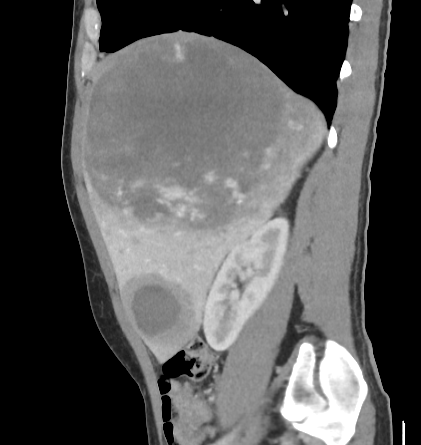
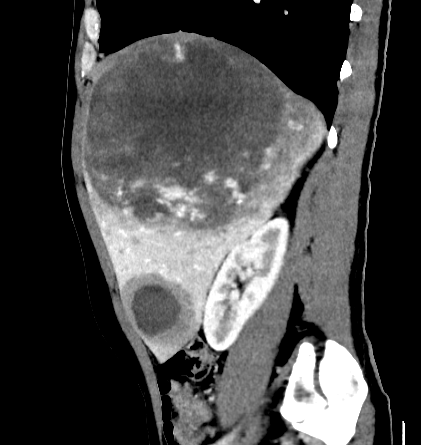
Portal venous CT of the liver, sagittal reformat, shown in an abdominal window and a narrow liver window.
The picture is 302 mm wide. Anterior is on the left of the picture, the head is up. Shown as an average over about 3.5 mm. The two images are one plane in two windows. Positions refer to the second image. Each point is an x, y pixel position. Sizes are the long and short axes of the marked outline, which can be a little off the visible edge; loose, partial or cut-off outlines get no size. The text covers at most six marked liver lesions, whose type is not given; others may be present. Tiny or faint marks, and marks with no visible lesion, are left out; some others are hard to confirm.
FINDINGS: This plane shows two marked liver lesions. (1) Large hypoattenuating lesion in the liver, subcapsular, at (188, 114). (2) Hypoattenuating lesion, 5.4 x 4.3 cm, in the liver, at (156, 319). Lesion 1 is partially enhancing, ranging from about 25 to 95 HU.
Summary: Multiple liver lesions.